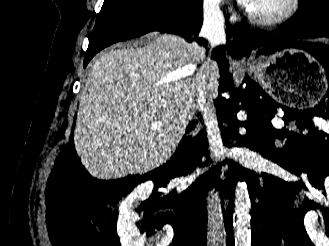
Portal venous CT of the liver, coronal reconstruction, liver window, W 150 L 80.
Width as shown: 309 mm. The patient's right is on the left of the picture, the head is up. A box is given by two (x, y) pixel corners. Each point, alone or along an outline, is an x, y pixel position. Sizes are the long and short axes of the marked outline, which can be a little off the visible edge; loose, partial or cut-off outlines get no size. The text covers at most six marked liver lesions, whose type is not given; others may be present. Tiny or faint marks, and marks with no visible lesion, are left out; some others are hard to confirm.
No liver lesion is outlined on this plane. The liver measures about 100 HU.